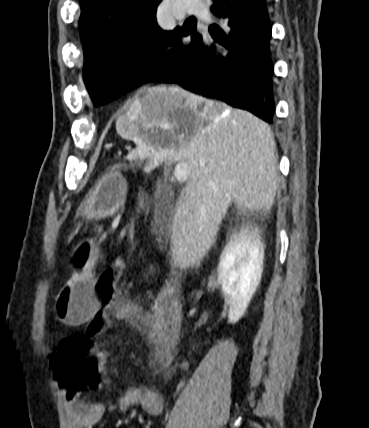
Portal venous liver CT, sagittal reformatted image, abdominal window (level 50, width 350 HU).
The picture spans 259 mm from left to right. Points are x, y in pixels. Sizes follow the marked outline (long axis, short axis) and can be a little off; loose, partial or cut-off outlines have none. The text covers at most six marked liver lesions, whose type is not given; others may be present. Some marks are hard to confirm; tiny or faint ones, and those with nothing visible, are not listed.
FINDINGS: There is a hypoattenuating lesion mainly in the right lobe, measuring about 74 by 46 mm. It measures about 65 HU against about 105 HU in the liver around it. It enhances only in part, measuring from about 25 to 115 HU.
Conclusion: Hypoattenuating lesion mainly in the right lobe, up to 7.4 cm here.